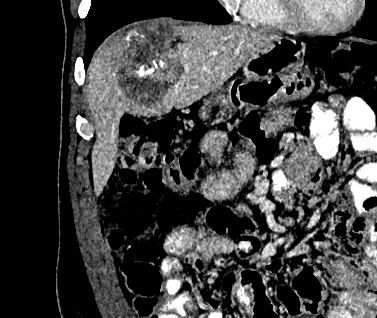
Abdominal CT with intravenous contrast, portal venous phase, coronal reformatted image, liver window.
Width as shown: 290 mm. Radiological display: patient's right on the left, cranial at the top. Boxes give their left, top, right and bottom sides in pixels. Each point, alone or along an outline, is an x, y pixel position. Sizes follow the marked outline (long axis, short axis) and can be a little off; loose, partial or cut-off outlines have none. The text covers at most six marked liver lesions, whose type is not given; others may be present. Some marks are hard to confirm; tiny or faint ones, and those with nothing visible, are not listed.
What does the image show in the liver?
A hypoattenuating lesion is seen mostly in the right hepatic lobe, subcapsular; it measures about 69 x 52 mm on this plane.
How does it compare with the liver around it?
It measures about 70 HU against about 110 HU in the liver around it. It shows heterogeneous contrast enhancement, from about 40 to 140 HU.
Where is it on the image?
Its bounding box is left=116, top=20, right=183, bottom=106.